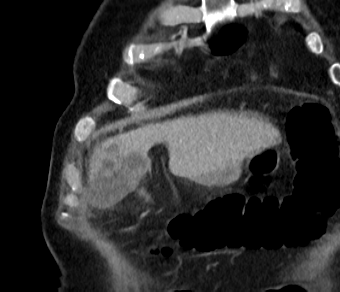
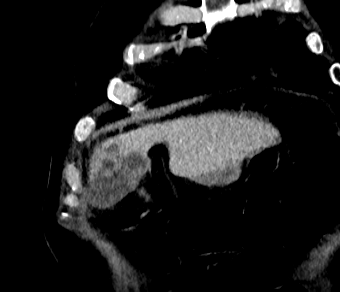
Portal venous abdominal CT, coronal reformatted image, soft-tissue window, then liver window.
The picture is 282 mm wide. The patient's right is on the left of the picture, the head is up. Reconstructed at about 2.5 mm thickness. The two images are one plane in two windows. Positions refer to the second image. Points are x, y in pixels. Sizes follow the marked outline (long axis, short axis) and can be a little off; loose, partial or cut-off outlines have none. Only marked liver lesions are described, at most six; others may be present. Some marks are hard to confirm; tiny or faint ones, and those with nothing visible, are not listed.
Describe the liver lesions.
This plane shows a hypoattenuating, poorly enhancing mass lesion in the liver, about 54 by 43 mm.
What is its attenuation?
It is hypoattenuating to the liver parenchyma by about 50 HU (40 versus 90 HU).